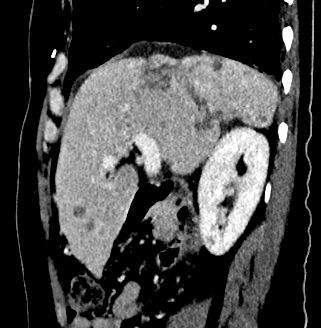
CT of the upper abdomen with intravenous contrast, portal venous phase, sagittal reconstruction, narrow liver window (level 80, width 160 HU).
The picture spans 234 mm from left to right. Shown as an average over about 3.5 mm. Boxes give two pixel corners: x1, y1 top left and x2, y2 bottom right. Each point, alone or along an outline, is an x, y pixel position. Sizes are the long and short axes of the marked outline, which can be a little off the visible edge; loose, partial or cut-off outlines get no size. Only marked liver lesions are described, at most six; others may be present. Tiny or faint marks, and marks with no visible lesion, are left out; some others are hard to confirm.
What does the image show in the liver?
This plane shows at least seven marked areas, which belong to at least five liver lesions. (1a) Hypoattenuating part, in the right lobe, at (156, 77). This plane passes near its edge. (2) Hypoattenuating lesion in the right lobe, toward the back, at (218, 115). (3) 0.9 cm hypoattenuating lesion in the liver, outline 76,207 83,207 84,212 81,216 74,215 74,210. (1b) Hypoattenuating part, in the right hepatic lobe, at (196, 99). Only its margin lies in this plane. (4) Hypoattenuating lesion, 0.6 cm, in the right liver lobe, posteriorly, within x1=214 y1=62 x2=221 y2=69. (5) Hypoattenuating focal lesion in the liver, at (89, 226). This plane passes near its edge. Lesion 4 is too small to characterize.
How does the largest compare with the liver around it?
Part 1a's attenuation is about 70 HU; the adjacent liver is about 95 HU.